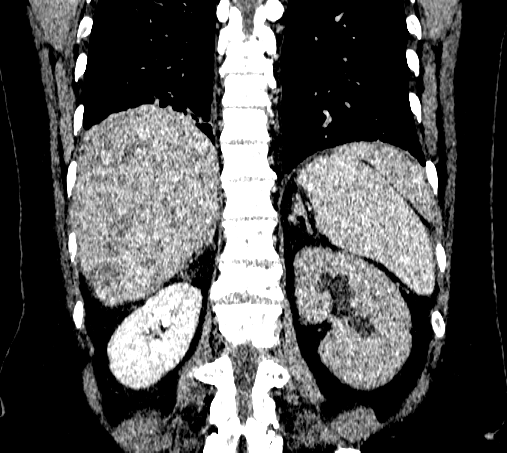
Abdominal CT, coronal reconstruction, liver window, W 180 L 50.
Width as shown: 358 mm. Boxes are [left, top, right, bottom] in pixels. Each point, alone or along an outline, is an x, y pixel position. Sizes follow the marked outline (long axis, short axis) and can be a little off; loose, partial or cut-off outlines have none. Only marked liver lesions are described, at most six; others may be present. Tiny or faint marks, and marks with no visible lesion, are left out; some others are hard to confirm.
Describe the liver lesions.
There are at least four marked areas on this plane; they are parts of at least two liver lesions. (1a) Hypoattenuating part in the right liver lobe, at (109, 272). (1b) Hypoattenuating part in the right lobe, at (112, 248). (2) Hypoattenuating focal lesion, in the right hepatic lobe, at (128, 152). (1c) Hypoattenuating part in the right lobe, at (119, 233).
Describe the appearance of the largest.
Part 1a measures about 45 HU against about 80 HU in the liver around it.